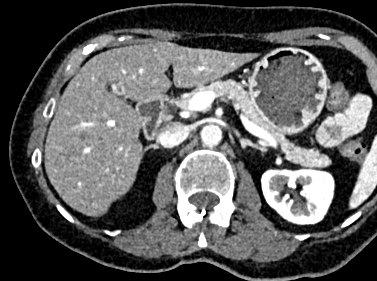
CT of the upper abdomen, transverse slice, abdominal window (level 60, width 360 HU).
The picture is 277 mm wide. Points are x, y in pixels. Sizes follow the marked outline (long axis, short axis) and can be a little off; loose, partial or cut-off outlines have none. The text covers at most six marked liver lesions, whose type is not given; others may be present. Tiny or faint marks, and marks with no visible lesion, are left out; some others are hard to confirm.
Description: No liver lesion is outlined on this slice.